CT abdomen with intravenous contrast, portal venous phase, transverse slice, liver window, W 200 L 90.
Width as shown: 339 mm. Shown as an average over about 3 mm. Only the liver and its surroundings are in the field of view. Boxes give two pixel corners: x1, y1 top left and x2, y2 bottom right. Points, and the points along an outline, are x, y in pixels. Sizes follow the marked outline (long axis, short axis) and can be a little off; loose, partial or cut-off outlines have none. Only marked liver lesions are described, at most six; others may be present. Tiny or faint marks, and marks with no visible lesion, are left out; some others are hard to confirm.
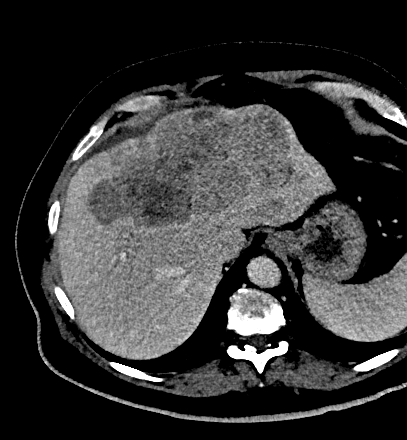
{"findings": "Hypoattenuating lesion in the liver, about 18.0 x 8.3 cm.", "appearance": "Its attenuation is about 70 HU; the adjacent liver is about 95 HU.", "position": "x1=88 y1=109 x2=294 y2=226.", "impression": "Hypoattenuating lesion in the liver, up to 18.0 cm here."}